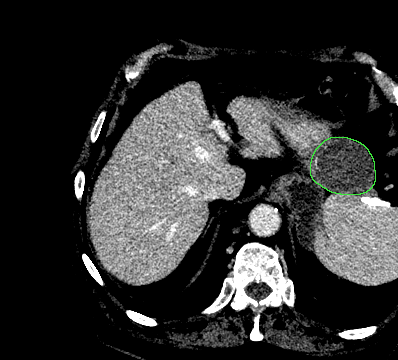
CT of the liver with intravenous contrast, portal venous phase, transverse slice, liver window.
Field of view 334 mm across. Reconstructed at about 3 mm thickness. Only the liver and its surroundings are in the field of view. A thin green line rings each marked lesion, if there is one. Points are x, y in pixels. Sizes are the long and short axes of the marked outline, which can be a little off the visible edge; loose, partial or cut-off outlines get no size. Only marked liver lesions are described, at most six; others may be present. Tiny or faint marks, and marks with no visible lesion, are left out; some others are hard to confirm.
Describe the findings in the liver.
Round poorly enhancing, hypoattenuating lesion in the left hepatic lobe, about 5.6 x 4.7 cm.
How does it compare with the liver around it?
It measures about 50 HU against about 110 HU in the liver around it.